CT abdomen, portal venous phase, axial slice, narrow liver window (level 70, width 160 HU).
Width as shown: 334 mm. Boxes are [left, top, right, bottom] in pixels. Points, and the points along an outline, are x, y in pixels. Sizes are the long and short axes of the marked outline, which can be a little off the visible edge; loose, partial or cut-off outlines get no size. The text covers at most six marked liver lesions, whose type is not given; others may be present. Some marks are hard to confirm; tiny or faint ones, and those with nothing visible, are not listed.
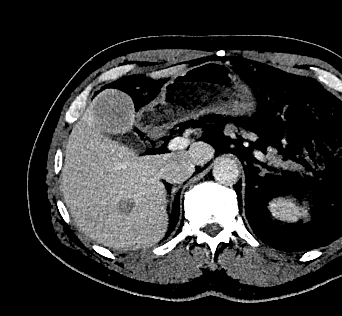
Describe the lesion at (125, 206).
Hypoattenuating focal lesion in the right hepatic lobe. It is larger on the slices below. Its attenuation is about 60 HU; the adjacent liver is about 85 HU.
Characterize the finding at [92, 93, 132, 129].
Round mildly hypoattenuating lesion mostly in the right hepatic lobe, subcapsular, about 42 x 38 mm. It is hypoattenuating to the liver parenchyma by about 10 HU (65 versus 75 HU).